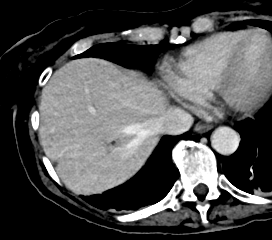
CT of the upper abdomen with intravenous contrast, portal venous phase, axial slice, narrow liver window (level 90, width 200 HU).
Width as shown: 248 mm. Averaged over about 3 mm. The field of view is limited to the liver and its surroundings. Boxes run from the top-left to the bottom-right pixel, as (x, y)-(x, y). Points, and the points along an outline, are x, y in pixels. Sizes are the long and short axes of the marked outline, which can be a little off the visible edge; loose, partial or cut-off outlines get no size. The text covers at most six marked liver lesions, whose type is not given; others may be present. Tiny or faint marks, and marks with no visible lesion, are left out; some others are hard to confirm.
Findings: Two focal liver lesions are marked on this slice. (1) Faintly hypoattenuating lesion in the right hepatic lobe, at (107, 146). (2) Hypoattenuating lesion, 6 x 4 mm, in the right lobe, posteriorly, within (53, 161)-(56, 166). Lesion 2 is too small to characterize. Lesion 1 is hypoattenuating to the liver parenchyma by about 15 HU (100 versus 115 HU).
IMPRESSION: Multiple liver lesions in the right lobe.